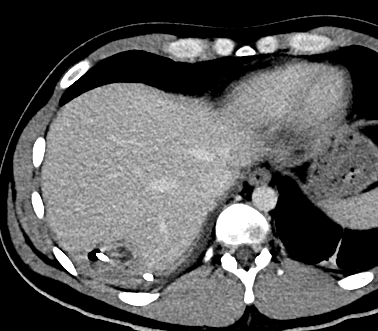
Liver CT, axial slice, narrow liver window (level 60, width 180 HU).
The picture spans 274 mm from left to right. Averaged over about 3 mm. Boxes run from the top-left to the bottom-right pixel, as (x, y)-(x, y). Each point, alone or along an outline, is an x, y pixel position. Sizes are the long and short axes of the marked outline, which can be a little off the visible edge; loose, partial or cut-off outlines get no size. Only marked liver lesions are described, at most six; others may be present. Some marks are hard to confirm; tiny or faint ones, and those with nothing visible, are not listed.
Lobulated hypoattenuating mass in the right hepatic lobe, posteriorly. It is hypoattenuating to the liver parenchyma by about 25 HU (50 versus 75 HU). It is heterogeneous, ranging from about 15 to 75 HU. Its outline is notched, as when neighboring lesions touch. It lies at (124, 264).